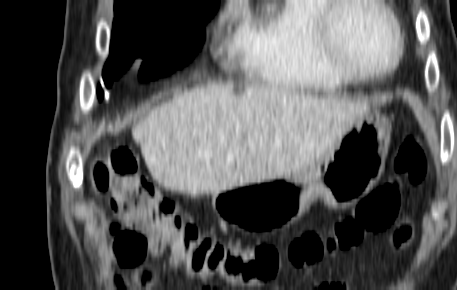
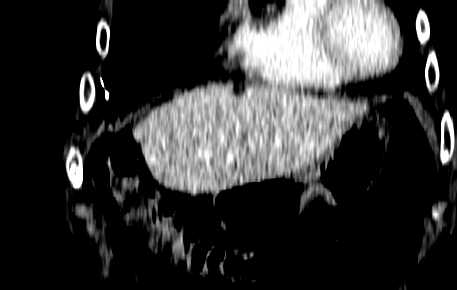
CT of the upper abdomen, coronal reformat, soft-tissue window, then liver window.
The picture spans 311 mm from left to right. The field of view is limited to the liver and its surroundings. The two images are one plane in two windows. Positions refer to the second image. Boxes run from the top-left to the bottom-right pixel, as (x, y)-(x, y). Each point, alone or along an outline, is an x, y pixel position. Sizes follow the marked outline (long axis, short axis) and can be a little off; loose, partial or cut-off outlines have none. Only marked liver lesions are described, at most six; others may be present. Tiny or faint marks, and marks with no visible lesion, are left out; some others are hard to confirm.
Description: Hypoattenuating lesion in the left liver lobe. It measures about 40 HU against about 135 HU in the liver around it. It is well circumscribed. It lies at (238, 93).
IMPRESSION: Hypoattenuating lesion in the left liver lobe on this plane.